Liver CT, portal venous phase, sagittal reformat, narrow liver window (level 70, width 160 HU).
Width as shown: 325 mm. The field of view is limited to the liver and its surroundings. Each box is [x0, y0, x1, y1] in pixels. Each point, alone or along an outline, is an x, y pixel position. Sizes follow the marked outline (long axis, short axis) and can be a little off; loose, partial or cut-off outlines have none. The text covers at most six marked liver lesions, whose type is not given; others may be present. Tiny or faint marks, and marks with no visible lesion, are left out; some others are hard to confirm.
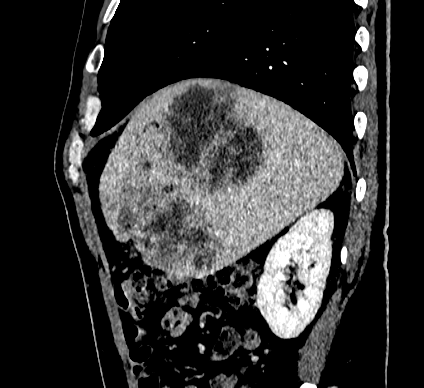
Description: There are three marked areas on this plane; they are parts of two liver lesions. (1a) Hypoattenuating part, 88 by 70 mm, in the right lobe, outline 194,82 203,85 225,82 234,86 235,107 239,117 246,124 257,129 261,137 262,161 241,186 225,187 211,194 203,191 157,151 158,124 167,113 173,98. (1b) Large hypoattenuating part, mainly in the right lobe, at (173, 231). (2) 8 mm hypoattenuating lesion in the liver, outline 145,161 148,161 150,163 150,167 147,170 145,170 142,165. At this size, lesion 2 is too small to characterize. Part 1a's attenuation is about 35 HU; the adjacent liver is about 90 HU. It enhances only in part, measuring from about 10 to 75 HU.
Impression: Multiple liver lesions. All are hypoattenuating to the liver.